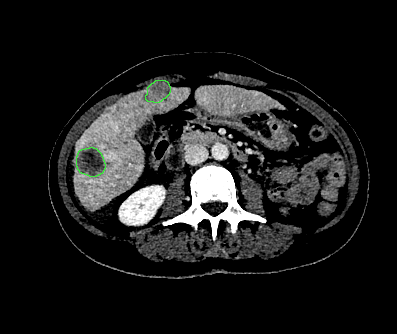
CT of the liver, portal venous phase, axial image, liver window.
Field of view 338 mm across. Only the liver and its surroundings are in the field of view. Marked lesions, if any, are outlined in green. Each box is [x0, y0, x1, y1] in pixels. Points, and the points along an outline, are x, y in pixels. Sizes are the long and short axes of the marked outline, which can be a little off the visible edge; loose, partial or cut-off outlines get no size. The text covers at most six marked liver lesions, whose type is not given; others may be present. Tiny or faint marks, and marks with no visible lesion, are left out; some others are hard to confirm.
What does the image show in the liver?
Two focal liver lesions are marked on this slice. (1) 2.6 x 2.3 cm round hypoattenuating, poorly enhancing lesion in the right hepatic lobe, at (89, 161). (2) Oval hypoattenuating lesion, 2.2 x 1.5 cm, in the liver, at (160, 89).
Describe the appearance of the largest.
Lesion 1 measures about 45 HU against about 110 HU in the liver around it.